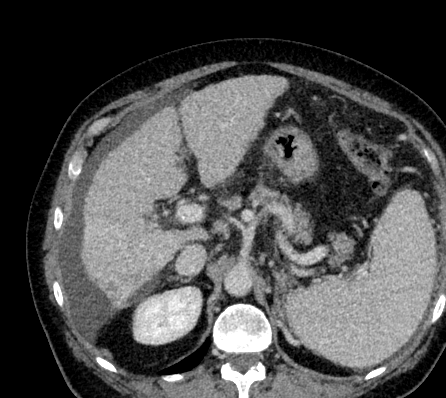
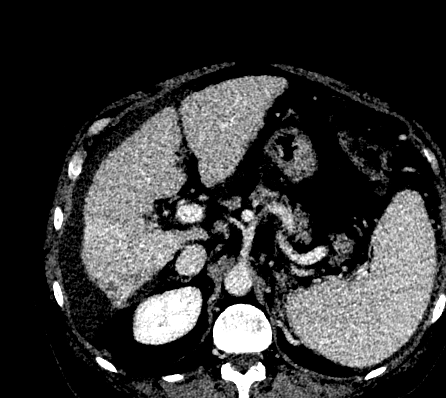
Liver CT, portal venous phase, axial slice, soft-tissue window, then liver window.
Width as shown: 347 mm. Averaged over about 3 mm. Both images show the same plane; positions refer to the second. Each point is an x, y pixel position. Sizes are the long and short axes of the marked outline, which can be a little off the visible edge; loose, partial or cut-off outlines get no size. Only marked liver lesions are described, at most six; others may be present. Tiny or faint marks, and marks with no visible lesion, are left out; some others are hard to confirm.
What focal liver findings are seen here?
Hypoattenuating lesion in the right lobe, toward the back. This slice passes near its lower end.
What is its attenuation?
Its attenuation is about 75 HU; the adjacent liver is about 105 HU.
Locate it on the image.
It lies at (113, 289).